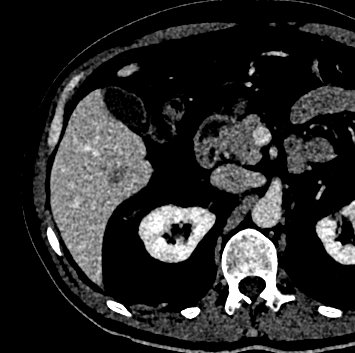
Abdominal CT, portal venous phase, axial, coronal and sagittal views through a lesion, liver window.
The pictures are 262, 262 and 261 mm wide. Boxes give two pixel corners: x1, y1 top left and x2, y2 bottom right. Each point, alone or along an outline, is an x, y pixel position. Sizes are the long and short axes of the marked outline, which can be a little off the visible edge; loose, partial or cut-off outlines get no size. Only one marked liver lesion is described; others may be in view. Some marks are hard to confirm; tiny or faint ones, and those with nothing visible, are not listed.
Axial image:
An oval hypoattenuating lesion is seen in the right liver lobe; it measures about 1.6 x 1.2 cm on this slice. It measures about 75 HU against about 105 HU in the liver around it. Its outline runs through 119,167 126,169 127,177 122,182 117,184 109,182 108,174 113,169.
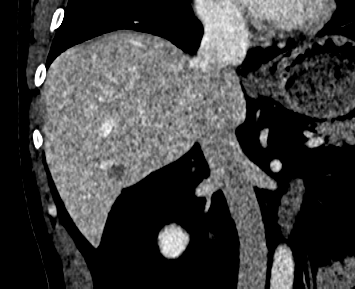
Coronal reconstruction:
1.5 x 1.4 cm. Its outline runs through 113,164 124,165 127,169 126,178 117,181 116,179 109,176 108,169.
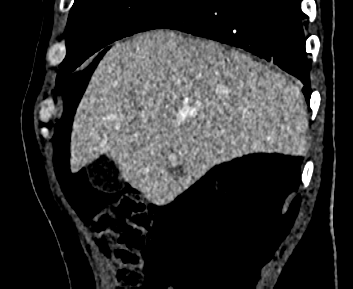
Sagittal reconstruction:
1.5 x 1.3 cm. Its edge follows 170,164 183,165 184,176 179,181 176,181 168,174 167,167.
Conclusion: The lesion spans 15 mm transverse, 13 mm anteroposterior and 13 mm craniocaudal, volume about 1.4 mL.